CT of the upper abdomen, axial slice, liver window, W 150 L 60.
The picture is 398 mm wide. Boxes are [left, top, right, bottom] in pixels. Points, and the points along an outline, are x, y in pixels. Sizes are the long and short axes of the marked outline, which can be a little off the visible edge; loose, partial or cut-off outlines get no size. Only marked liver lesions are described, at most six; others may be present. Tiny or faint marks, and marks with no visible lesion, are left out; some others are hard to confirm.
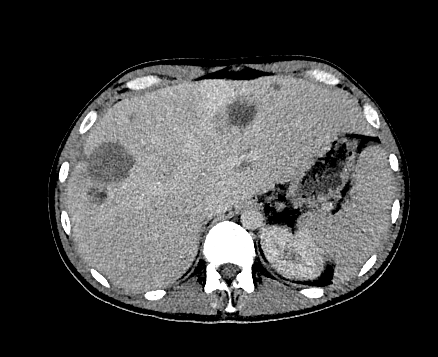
- Findings: This slice shows at least five marked areas, which belong to at least four liver lesions. (1a) Rounded hypoattenuating part in the right lobe, at (110, 163). This slice passes near its lower end. (2) Hypoattenuating mass lesion, in the left liver lobe, at (241, 112). This slice passes near its lower end. (1b) Round hypoattenuating part in the right liver lobe, at (96, 195). It is larger on the slices above. (3) 7 mm hypoattenuating lesion in the left lobe, within [272, 83, 279, 89]. (4) Hypoattenuating lesion, 5 mm, in the liver, within [129, 115, 133, 119]. Lesions 3 and 4 are too small to characterize.
- Appearance: Part 1a is hypoattenuating to the liver parenchyma by about 35 HU (45 versus 80 HU).
- Impression: Multiple liver lesions in both lobes. All are hypoattenuating to the liver.